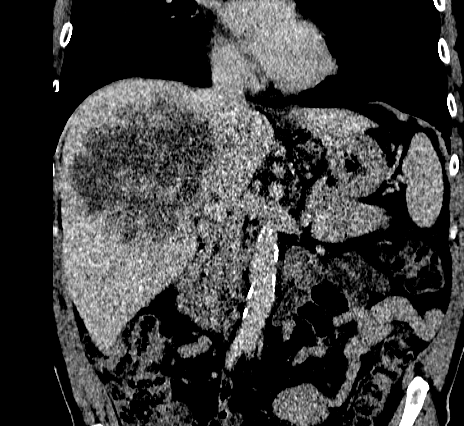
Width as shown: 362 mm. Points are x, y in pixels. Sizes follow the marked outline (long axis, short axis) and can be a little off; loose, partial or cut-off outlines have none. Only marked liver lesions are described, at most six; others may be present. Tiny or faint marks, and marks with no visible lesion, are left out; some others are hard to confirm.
CT abdomen, coronal reformatted image, liver window, W 150 L 70.
{"findings": "Large hypoattenuating lesion in the right lobe.", "appearance": "Its attenuation is about 40 HU; the adjacent liver is about 80 HU.", "position": "It lies at (142, 172).", "impression": "Large hypoattenuating lesion in the right lobe."}